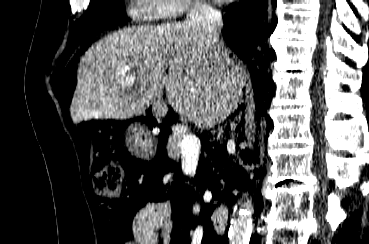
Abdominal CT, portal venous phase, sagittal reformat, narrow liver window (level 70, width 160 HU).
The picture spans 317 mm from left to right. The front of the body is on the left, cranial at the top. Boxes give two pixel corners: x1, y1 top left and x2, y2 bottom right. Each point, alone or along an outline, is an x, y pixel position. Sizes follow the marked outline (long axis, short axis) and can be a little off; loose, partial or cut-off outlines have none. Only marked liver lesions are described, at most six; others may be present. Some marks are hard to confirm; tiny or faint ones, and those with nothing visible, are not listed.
Description: A mass lesion with heterogeneous contrast enhancement is seen in the left liver lobe. Its values run from about 50 to 120 HU. Location on the image: (129, 79).
Summary: Mass lesion with heterogeneous contrast enhancement in the left liver lobe on this plane.